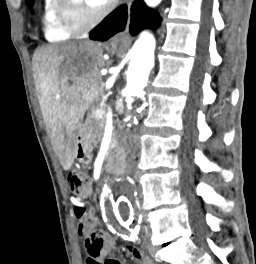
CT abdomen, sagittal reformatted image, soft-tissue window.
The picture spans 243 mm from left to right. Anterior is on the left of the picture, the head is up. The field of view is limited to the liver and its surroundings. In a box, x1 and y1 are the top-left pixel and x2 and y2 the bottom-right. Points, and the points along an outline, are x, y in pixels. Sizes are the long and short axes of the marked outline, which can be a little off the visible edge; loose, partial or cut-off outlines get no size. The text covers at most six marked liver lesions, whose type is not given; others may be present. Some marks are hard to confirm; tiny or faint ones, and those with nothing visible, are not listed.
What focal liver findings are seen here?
Round hypoattenuating mass lesion mostly in the left hepatic lobe, about 40 x 37 mm.
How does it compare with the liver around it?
It measures about 65 HU against about 100 HU in the liver around it.
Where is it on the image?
Outline: 69,43 77,43 88,48 89,50 95,54 96,61 94,69 87,77 61,77 59,76 58,63 62,58 60,52.